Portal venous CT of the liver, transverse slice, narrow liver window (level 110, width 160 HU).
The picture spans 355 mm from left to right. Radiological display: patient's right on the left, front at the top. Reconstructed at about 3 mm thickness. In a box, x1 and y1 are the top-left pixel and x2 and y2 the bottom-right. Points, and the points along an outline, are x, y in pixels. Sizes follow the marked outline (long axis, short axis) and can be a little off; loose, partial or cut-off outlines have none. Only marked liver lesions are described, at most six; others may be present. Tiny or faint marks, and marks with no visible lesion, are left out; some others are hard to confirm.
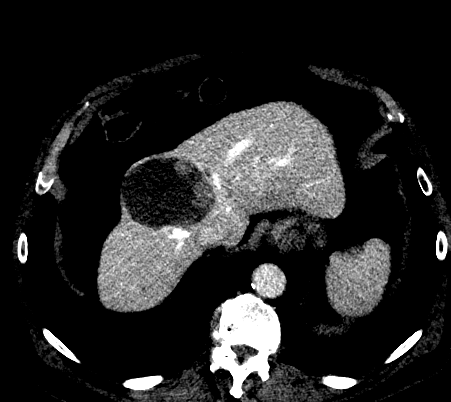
{"findings": "This slice shows an ovoid hypoattenuating lesion in the liver, subcapsular, about 7.5 x 5.6 cm.", "appearance": "Its attenuation is about 40 HU; the adjacent liver is about 130 HU. It enhances only in part. It is well circumscribed.", "position": "Its edge follows 169,157 189,162 201,172 207,174 206,178 212,186 214,202 207,213 198,222 190,226 182,227 167,224 155,228 138,222 129,215 122,201 121,187 126,175 135,166 150,159.", "impression": "Ovoid hypoattenuating lesion, 7.5 cm, in the liver."}